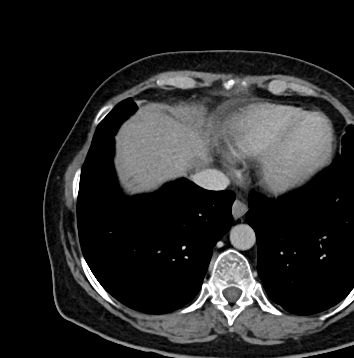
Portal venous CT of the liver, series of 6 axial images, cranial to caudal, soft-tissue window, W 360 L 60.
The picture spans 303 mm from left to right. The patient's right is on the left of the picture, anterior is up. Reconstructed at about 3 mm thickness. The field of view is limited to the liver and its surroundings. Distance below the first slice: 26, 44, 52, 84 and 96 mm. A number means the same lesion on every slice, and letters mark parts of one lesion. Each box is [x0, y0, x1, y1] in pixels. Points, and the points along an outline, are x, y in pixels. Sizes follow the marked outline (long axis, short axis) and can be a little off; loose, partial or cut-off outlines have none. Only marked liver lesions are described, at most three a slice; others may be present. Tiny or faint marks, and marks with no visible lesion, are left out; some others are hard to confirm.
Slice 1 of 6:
(1) This slice shows a hypoattenuating, poorly enhancing lesion in the liver, about 13 x 11 mm. It measures about 50 HU against about 80 HU in the liver around it. It lies within [190, 158, 201, 172].
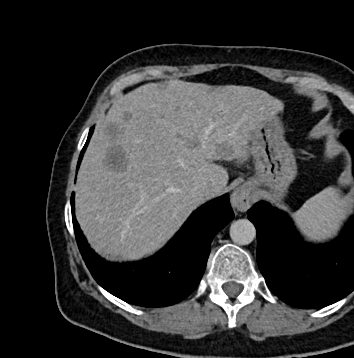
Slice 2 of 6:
This slice shows at least five marked areas, which belong to at least four liver lesions. (2) 24 x 22 mm poorly enhancing, hypoattenuating lesion in the right hepatic lobe, within [103, 145, 128, 171]. (3a) Rounded poorly enhancing, hypoattenuating part, 16 x 14 mm, in the right hepatic lobe, toward the front, within [104, 123, 122, 139]. (4) 16 x 13 mm hypoattenuating, poorly enhancing lesion in the left lobe, within [215, 143, 233, 157]. Lesion 2 is hypoattenuating to the liver parenchyma by about 35 HU (40 versus 75 HU).
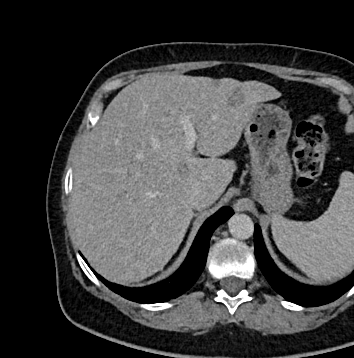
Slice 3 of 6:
This slice shows at least three marked liver lesions. (5) Hypoattenuating focal lesion, 18 x 14 mm, in the left lobe, within [227, 87, 244, 106]. (6) 11 x 10 mm round hypoattenuating focal lesion in the liver, within [178, 164, 189, 175]. (7) Hypoattenuating lesion, in the left liver lobe, at (216, 83). Lesion 5's attenuation is about 50 HU; the adjacent liver is about 80 HU.
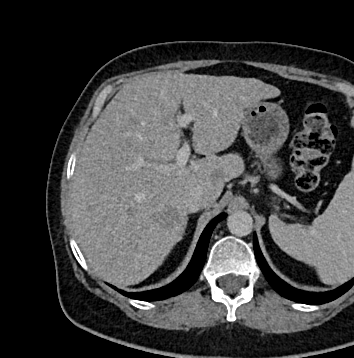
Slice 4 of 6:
At least three marked liver lesions are seen on this slice. (8) 24 x 20 mm hypoattenuating lesion in the right hepatic lobe, within [152, 206, 179, 228]. (9) 12 x 11 mm round poorly enhancing, hypoattenuating lesion in the liver, within [210, 170, 224, 182]. (10) Hypoattenuating lesion, 4 mm, in the right hepatic lobe, within [127, 209, 130, 213]. Lesion 10 is too small to characterize. Lesion 8's attenuation is about 55 HU; the adjacent liver is about 80 HU.
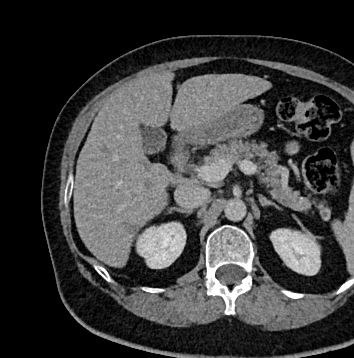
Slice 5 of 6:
Three focal liver lesions are marked on this slice. (11) 10 x 9 mm round hypoattenuating lesion in the right lobe, posteriorly, within [126, 224, 136, 233]. (12) 8 mm hypoattenuating lesion in the right liver lobe, within [144, 180, 152, 188]. (13) Hypoattenuating lesion, in the right lobe, at (105, 149). It is larger on the slices above. Lesion 11 measures about 50 HU against about 80 HU in the liver around it.
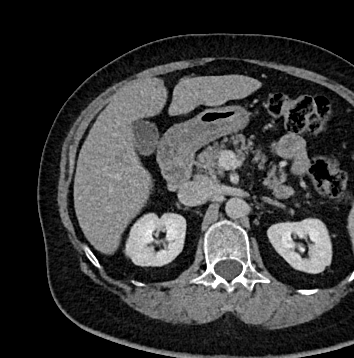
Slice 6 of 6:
(14) A hypoattenuating focal lesion is seen in the right lobe; it measures about 8 mm on this slice. It lies within [115, 154, 123, 161].
Summary: The scan holds more than 15 marked liver lesions in both lobes. The largest by volume spans 22 mm transverse, 24 mm anteroposterior and 22 mm craniocaudal, volume about 5.8 mL.